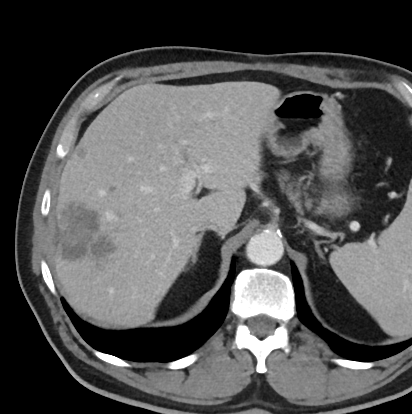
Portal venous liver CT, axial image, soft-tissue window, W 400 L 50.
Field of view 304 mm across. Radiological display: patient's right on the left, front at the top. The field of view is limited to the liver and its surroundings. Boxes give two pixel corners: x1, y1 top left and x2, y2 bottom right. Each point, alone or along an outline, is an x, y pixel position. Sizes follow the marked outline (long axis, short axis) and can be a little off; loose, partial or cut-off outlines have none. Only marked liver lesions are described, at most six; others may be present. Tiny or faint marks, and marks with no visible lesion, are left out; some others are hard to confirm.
{"findings": "Two marked liver lesions are seen on this slice. (1) Poorly enhancing, hypoattenuating mass in the right liver lobe, at (76, 234). (2) 7 mm hypoattenuating focal lesion in the right hepatic lobe, toward the front, within x1=77 y1=148 x2=85 y2=156. At this size, lesion 2 is too small to characterize.", "appearance": "Lesion 1 measures about 45 HU against about 95 HU in the liver around it.", "impression": "Two liver lesions in the right lobe on this slice."}